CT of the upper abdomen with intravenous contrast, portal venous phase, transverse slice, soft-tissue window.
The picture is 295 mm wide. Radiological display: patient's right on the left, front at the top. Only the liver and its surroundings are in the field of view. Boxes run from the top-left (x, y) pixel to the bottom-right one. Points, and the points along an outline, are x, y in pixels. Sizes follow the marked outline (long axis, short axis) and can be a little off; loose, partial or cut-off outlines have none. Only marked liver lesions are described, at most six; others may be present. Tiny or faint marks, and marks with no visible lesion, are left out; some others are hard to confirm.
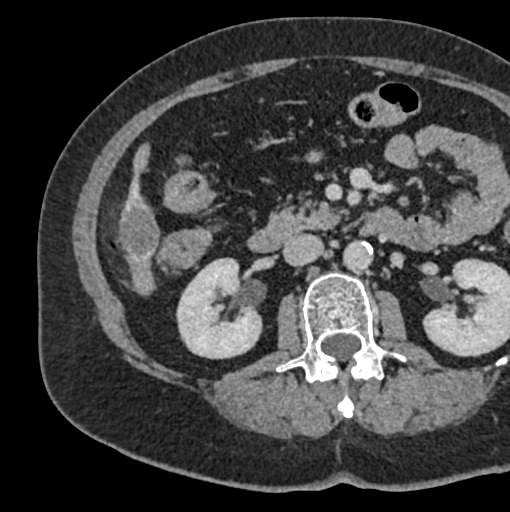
This slice shows a round lesion in the right liver lobe, about 25 x 22 mm. Its edge follows 134,212 147,214 152,219 157,231 154,245 143,254 137,254 128,249 121,238 122,222 127,215.